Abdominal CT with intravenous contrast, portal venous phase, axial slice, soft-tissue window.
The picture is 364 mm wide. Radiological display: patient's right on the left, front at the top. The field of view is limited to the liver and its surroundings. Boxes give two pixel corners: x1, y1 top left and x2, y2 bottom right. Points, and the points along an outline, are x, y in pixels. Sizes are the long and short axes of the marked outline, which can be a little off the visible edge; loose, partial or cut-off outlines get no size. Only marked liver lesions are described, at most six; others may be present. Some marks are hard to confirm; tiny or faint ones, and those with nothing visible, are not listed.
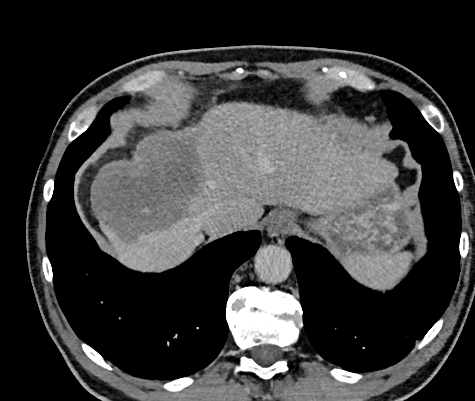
On this image: There is a poorly enhancing, hypoattenuating lesion mostly in the right hepatic lobe, measuring about 95 x 62 mm. It measures about 50 HU against about 95 HU in the liver around it. Position: x1=92 y1=136 x2=203 y2=243.
Summary: Poorly enhancing, hypoattenuating lesion mostly in the right hepatic lobe, 9.5 cm on this slice.